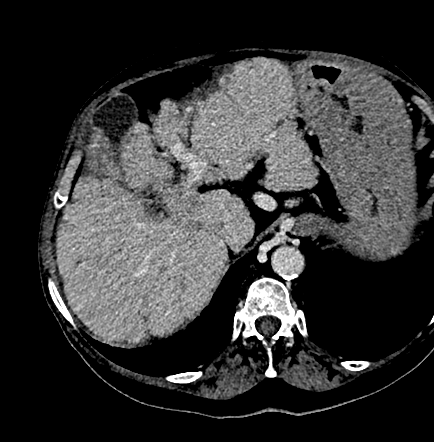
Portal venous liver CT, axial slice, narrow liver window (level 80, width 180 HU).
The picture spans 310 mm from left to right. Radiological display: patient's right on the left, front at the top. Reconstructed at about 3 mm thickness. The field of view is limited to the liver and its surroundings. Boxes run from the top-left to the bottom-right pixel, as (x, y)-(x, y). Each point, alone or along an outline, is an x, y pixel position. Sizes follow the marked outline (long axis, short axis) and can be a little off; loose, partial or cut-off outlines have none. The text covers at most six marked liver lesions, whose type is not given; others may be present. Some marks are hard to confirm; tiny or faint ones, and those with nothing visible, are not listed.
On this image: A hypoattenuating focal lesion is seen in the right lobe; it measures about 3 mm on this slice. At this size it is too small to characterize. It lies within (144, 317)-(147, 320).
Conclusion: Hypoattenuating focal lesion, 3 mm, in the right lobe.